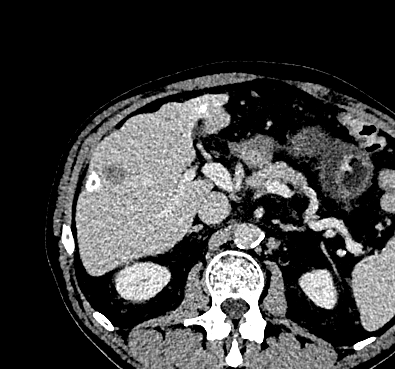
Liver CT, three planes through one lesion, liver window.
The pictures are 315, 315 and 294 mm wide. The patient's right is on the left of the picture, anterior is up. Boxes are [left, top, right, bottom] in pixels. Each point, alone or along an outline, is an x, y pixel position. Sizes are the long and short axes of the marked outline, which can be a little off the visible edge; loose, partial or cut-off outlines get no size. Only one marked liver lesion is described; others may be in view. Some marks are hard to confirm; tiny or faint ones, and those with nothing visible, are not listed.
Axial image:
There is an ovoid hypoattenuating lesion in the right hepatic lobe, measuring about 20 x 15 mm. Its attenuation is about 50 HU; the adjacent liver is about 80 HU. It lies within [102, 165, 126, 183].
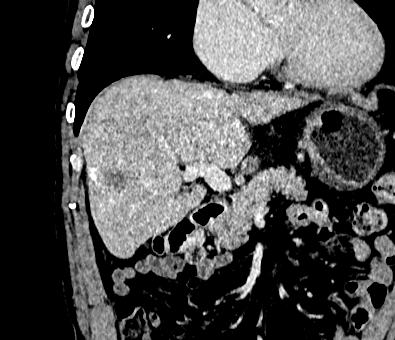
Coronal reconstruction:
20 x 16 mm. Its bounding box is [102, 168, 126, 188].
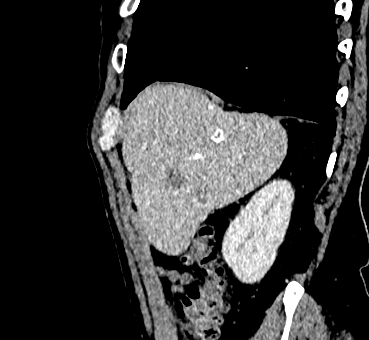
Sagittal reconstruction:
18 x 16 mm. Location on the image: [164, 168, 183, 187].
Impression: The lesion spans 20 mm transverse, 16 mm anteroposterior and 17 mm craniocaudal, volume about 2.6 mL.